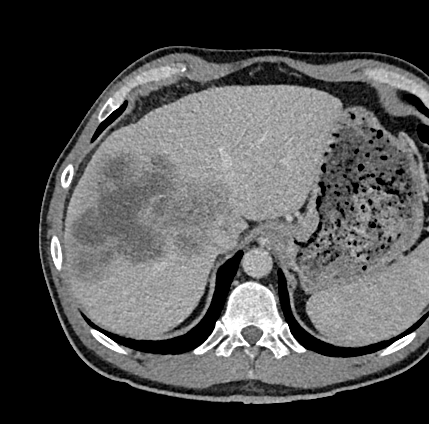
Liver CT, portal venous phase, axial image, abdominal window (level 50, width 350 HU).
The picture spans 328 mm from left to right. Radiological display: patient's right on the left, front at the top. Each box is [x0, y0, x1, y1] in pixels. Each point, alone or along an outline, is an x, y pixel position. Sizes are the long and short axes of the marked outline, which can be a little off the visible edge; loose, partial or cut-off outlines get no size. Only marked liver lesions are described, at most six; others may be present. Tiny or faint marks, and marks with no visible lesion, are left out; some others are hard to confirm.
{"findings": "Lobulated hypoattenuating lesion mainly in the right lobe, about 136 by 89 mm overall.", "appearance": "It is hypoattenuating to the liver parenchyma by about 45 HU (45 versus 90 HU). It is partially enhancing, ranging from about 10 to 80 HU. It could be a cluster of lesions or two adjacent lesions that have merged.", "position": "Its outline runs through 120,153 139,158 163,155 182,180 219,180 230,193 239,228 233,233 214,231 212,242 198,254 185,255 169,241 164,254 156,260 134,263 117,257 101,279 90,282 77,278 69,262 70,225 92,201 96,161.", "impression": "Lobulated hypoattenuating lesion mainly in the right lobe, 13.6 cm on this slice."}